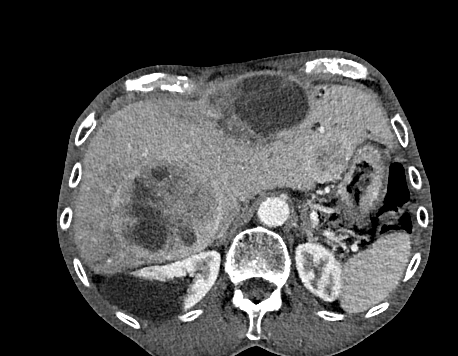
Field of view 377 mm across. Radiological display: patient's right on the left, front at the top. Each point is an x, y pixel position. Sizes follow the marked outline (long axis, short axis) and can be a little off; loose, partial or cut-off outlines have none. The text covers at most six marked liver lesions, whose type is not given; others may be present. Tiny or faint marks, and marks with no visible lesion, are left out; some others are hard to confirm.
Portal venous CT of the liver, axial slice, narrow liver window (level 80, width 200 HU).
Description: This slice shows three marked liver lesions. (1) 8.4 x 7.6 cm rounded hypoattenuating mass mainly in the right lobe, at (165, 210). (2) Large hypoattenuating, poorly enhancing mass lesion in the left liver lobe, at (256, 110). This slice passes near its upper end. (3) Mildly hypoattenuating focal lesion in the left lobe, at (333, 155). Lesion 1 is hypoattenuating to the liver parenchyma by about 30 HU (65 versus 95 HU). It is partially enhancing, ranging from about 25 to 90 HU.
Impression: Multiple liver lesions in both lobes. All are hypoattenuating to the liver.